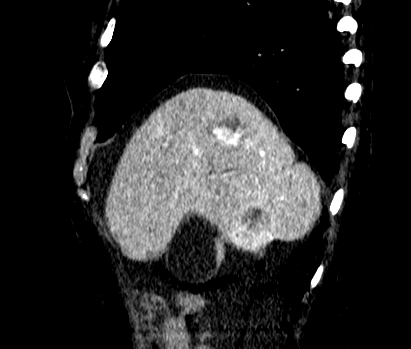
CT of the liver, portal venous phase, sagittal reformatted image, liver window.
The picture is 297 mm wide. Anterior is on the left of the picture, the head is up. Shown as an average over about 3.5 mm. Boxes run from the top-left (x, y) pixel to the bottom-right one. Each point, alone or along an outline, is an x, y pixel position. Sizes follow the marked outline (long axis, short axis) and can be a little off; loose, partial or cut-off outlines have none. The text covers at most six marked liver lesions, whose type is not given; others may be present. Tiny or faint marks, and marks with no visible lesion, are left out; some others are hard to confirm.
This plane shows two marked liver lesions. (1) Rounded heterogeneously enhancing lesion, 24 x 23 mm, in the right liver lobe, within (211, 116) to (242, 146). (2) Hypoattenuating lesion, 18 x 16 mm, in the right hepatic lobe, within (243, 208) to (267, 229).